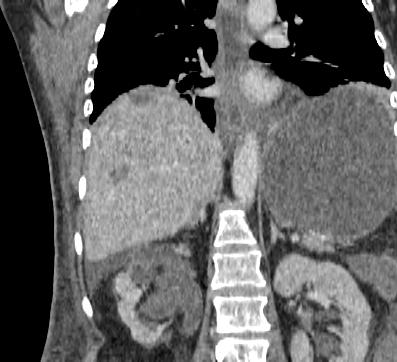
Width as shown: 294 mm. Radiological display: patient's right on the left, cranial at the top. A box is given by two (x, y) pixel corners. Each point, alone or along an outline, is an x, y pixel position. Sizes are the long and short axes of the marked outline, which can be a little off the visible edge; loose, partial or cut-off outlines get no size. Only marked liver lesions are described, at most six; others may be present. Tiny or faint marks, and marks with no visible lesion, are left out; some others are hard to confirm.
CT of the liver with intravenous contrast, portal venous phase, coronal reformat, soft-tissue window, W 400 L 40.
Description: Two focal liver lesions are marked on this plane. (1) 20 by 14 mm ovoid hypoattenuating, poorly enhancing focal lesion in the right hepatic lobe, abutting the liver capsule, within (130, 89)-(155, 107). (2) 18 by 15 mm poorly enhancing, hypoattenuating focal lesion in the right hepatic lobe, within (110, 162)-(129, 183). Lesion 1 is hypoattenuating to the liver parenchyma by about 55 HU (35 versus 90 HU).
IMPRESSION: Multiple liver lesions in the right lobe, up to 2.0 cm here.